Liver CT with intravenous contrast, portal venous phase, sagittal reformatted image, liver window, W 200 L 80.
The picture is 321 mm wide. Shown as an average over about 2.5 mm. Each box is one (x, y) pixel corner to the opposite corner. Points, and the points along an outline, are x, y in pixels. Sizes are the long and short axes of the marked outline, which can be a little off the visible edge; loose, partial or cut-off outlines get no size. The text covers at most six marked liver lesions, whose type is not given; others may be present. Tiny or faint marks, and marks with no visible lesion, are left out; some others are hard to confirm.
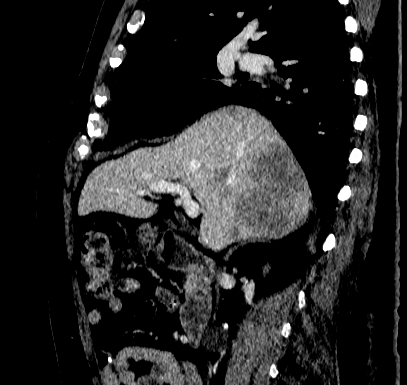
- Findings: Three focal liver lesions are marked on this plane. (1) Hypoattenuating, poorly enhancing mass, 84 x 55 mm, in the right hepatic lobe, subcapsular, within (229, 143) to (303, 237). (2) Hypoattenuating lesion, in the liver, at (221, 175). This plane passes near its edge. (3) Ovoid hypoattenuating lesion, in the liver, abutting the liver capsule, at (231, 110). This plane passes near its edge.
- Appearance: Lesion 1 measures about 60 HU against about 95 HU in the liver around it.
- Impression: Three liver lesions, the largest 8.4 cm on this plane. All are hypoattenuating to the liver.